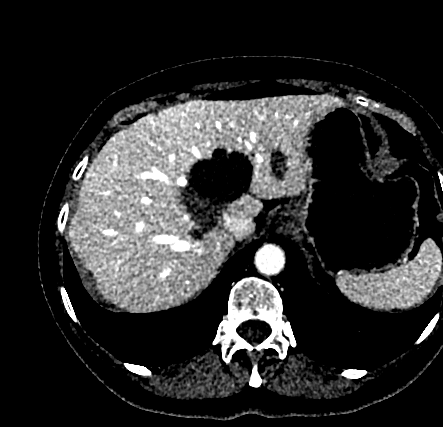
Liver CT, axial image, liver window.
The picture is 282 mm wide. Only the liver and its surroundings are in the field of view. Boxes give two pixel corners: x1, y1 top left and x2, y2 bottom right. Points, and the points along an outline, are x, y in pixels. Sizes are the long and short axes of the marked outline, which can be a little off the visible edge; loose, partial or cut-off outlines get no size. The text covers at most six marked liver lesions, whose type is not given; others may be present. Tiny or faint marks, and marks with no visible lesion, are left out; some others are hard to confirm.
Findings: Two marked liver lesions are seen on this slice. (1) 62 by 37 mm hypoattenuating focal lesion in the liver, within x1=182 y1=149 x2=252 y2=239. (2) Hypoattenuating lesion, 18 by 12 mm, in the left hepatic lobe, within x1=269 y1=150 x2=287 y2=178. Lesion 1 is heterogeneous. It is well circumscribed.
Summary: Multiple liver lesions, up to 6.2 cm here.